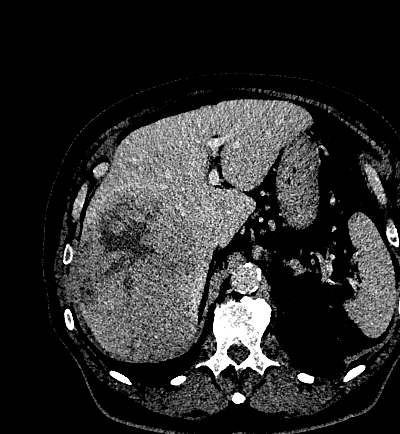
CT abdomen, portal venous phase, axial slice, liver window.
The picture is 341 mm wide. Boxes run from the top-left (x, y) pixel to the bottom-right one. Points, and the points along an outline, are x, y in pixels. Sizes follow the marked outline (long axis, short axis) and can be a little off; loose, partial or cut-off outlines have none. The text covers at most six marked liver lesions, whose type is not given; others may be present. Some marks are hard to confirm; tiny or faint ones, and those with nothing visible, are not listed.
FINDINGS: A large hypoattenuating mass lesion is seen mostly in the right hepatic lobe. It measures about 75 HU against about 95 HU in the liver around it. Position: (139, 295).
Conclusion: Large hypoattenuating mass lesion mostly in the right hepatic lobe on this slice.